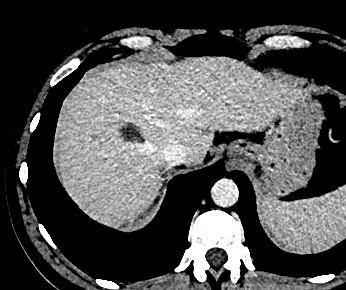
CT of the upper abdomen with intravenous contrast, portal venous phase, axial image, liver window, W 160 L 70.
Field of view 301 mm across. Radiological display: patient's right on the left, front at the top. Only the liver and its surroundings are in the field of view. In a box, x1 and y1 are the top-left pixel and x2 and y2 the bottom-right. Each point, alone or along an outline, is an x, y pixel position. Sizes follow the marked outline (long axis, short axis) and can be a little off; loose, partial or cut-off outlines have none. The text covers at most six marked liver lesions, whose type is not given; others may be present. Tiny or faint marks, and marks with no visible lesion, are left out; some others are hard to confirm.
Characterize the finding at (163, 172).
Hypoattenuating lesion in the right lobe.
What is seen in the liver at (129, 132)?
Oval hypoattenuating lesion mainly in the right lobe, about 22 x 15 mm. It is hypoattenuating to the liver parenchyma by about 80 HU (25 versus 105 HU). It is well circumscribed.